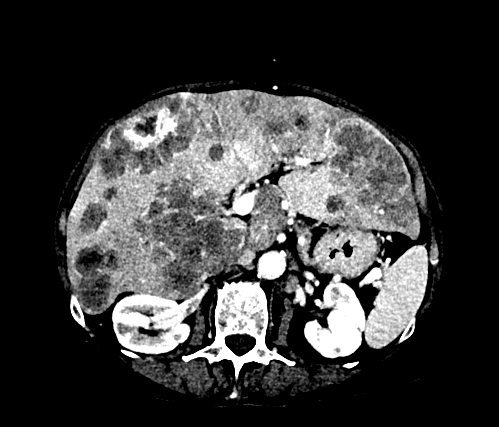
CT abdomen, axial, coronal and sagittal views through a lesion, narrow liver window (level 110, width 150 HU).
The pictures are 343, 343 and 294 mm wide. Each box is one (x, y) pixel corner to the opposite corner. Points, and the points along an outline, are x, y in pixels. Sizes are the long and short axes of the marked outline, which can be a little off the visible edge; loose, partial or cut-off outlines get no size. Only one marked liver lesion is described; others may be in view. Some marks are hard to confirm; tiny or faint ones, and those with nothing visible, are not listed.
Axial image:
There is a hypoattenuating lesion in the right hepatic lobe, toward the back, measuring about 4.4 x 3.0 cm. Its attenuation is about 70 HU; the adjacent liver is about 125 HU. Its attenuation is heterogeneous, from about 35 to 100 HU. It lies within (75, 247) to (118, 310).
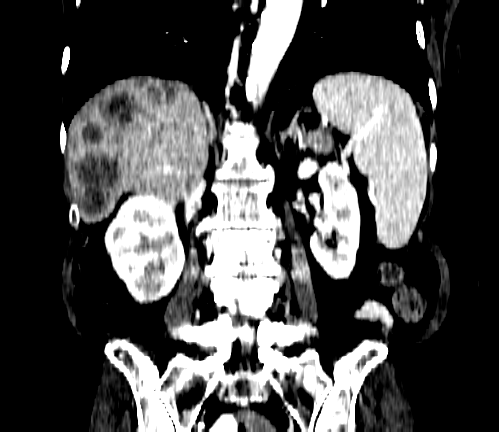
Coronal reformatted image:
4.8 x 3.0 cm. Its bounding box is (76, 148) to (119, 217).
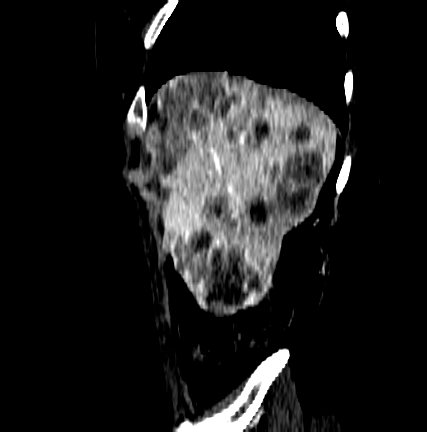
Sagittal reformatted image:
Position: (295, 188).
IMPRESSION: Hypoattenuating lesion in the right hepatic lobe.